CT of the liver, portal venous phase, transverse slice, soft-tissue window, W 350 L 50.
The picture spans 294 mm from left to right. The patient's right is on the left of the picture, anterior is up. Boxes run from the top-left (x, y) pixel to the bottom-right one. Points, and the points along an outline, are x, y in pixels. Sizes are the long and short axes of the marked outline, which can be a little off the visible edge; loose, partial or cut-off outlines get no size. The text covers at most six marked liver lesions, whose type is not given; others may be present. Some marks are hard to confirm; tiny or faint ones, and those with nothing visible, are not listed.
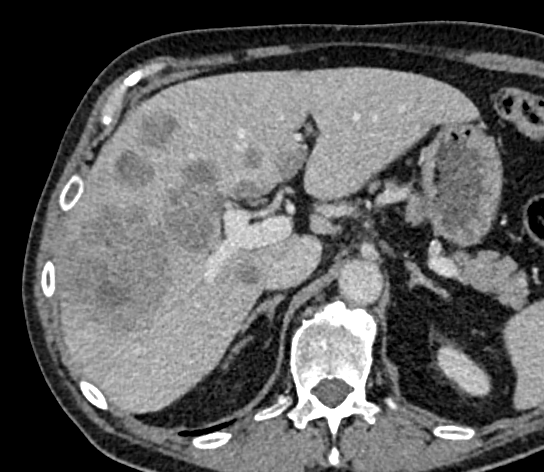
FINDINGS: This slice shows at least seven marked areas, which belong to at least four liver lesions. (1a) Lobulated hypoattenuating part in the right hepatic lobe, 110 by 62 mm overall, outline 195,160 215,166 225,198 215,233 200,251 175,249 169,255 170,283 160,308 139,330 115,335 63,299 60,253 104,206 140,207 157,218 167,192 180,183 182,169. (1b) Round hypoattenuating, poorly enhancing part, 23 by 21 mm, in the right lobe, within (113, 150) to (154, 188). (1c) 24 by 19 mm hypoattenuating, poorly enhancing part mostly in the right hepatic lobe, within (138, 112) to (176, 148). (2) Hypoattenuating lesion, 15 by 13 mm, in the left hepatic lobe, subcapsular, within (276, 152) to (301, 176). (3) Round poorly enhancing, hypoattenuating focal lesion, 14 by 12 mm, in the right lobe, within (236, 261) to (260, 283). (1d) Poorly enhancing, hypoattenuating part, 12 by 9 mm, in the right lobe, within (234, 182) to (256, 197). Part 1a is hypoattenuating to the liver parenchyma by about 35 HU (65 versus 100 HU). It may consist of adjoining lesions.
IMPRESSION: Multiple liver lesions in both lobes, up to 11.0 cm here. All are hypoattenuating to the liver.